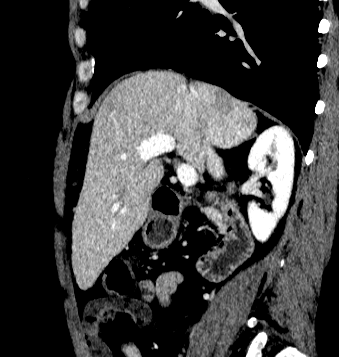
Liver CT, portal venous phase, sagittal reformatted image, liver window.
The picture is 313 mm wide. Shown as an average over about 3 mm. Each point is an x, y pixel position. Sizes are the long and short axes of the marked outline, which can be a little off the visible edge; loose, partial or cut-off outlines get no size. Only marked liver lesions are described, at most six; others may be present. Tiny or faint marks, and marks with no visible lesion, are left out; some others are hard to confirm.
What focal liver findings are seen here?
This plane shows an ovoid hypoattenuating focal lesion in the right liver lobe, toward the back, subcapsular, about 23 by 16 mm.
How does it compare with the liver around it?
It is hypoattenuating to the liver parenchyma by about 25 HU (90 versus 115 HU).
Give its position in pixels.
Position: (223, 104).